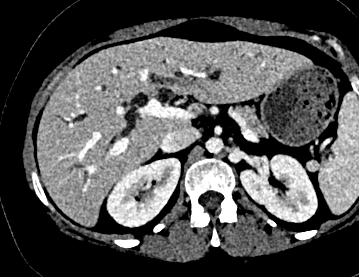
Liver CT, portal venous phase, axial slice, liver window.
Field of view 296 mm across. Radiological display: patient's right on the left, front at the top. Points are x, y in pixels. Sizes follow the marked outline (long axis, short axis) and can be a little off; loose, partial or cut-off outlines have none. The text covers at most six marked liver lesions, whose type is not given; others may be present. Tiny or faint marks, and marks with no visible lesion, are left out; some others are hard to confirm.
- Findings: This slice shows a hypoattenuating lesion in the liver.
- Appearance: It measures about 65 HU against about 95 HU in the liver around it. It is partially enhancing, ranging from about 15 to 105 HU.
- Position: (165, 86).
- Impression: Hypoattenuating lesion in the liver on this slice.